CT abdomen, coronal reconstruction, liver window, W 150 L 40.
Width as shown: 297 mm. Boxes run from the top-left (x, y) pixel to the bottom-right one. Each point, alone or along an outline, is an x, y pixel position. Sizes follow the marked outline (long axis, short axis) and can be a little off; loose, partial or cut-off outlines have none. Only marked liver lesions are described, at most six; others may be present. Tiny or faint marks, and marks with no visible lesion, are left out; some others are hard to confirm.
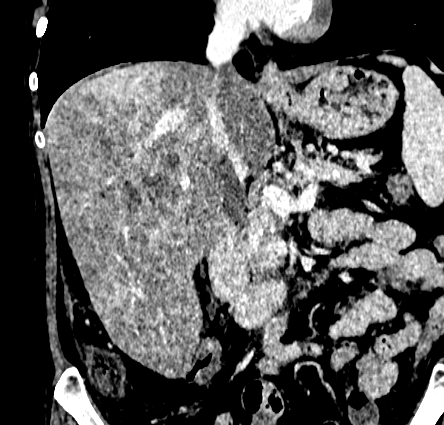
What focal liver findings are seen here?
A hypoattenuating lesion is seen in the liver.
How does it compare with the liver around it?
It measures about 30 HU against about 50 HU in the liver around it.
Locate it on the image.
It lies at (244, 125).